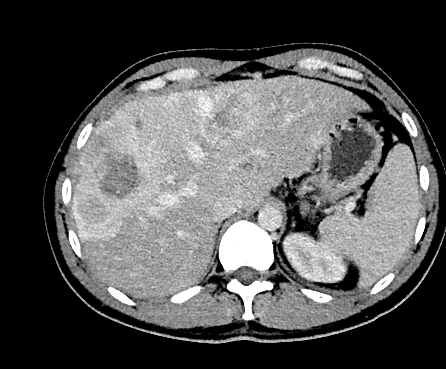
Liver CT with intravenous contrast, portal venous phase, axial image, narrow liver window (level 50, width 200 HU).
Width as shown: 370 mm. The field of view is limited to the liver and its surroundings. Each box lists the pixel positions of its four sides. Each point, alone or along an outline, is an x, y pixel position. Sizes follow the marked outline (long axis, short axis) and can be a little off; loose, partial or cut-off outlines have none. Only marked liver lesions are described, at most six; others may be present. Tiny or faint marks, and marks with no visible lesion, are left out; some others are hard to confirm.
- Findings: This slice shows at least three marked areas, which belong to at least two liver lesions. (1a) Large part with heterogeneous contrast enhancement, in the right liver lobe, at (113, 176). (2) Faintly hypoattenuating mass, in the left liver lobe, at (229, 117). (1b) 7 mm hypoattenuating part in the right lobe, anteriorly, within left=135, top=120, right=141, bottom=128.
- Impression: Multiple liver lesions in both lobes.